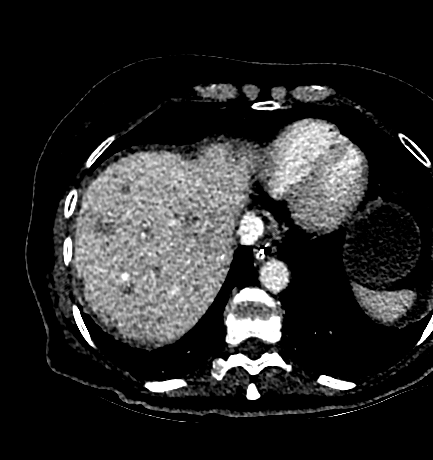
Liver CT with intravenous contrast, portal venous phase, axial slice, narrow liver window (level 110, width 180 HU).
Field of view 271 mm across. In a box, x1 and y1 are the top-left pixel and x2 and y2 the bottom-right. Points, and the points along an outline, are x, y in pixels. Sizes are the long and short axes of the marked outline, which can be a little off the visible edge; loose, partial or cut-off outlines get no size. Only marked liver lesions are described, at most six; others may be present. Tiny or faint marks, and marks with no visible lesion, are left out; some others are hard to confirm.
Findings: Three focal liver lesions are marked on this slice. (1) Hypoattenuating lesion in the liver, at (192, 221). This slice passes near its upper end. (2) Hypoattenuating focal lesion in the right hepatic lobe, at (104, 227). This slice passes near its upper end. (3) Hypoattenuating lesion, 0.4 cm, in the right liver lobe, within x1=123 y1=187 x2=128 y2=191. Lesion 3 is too small to characterize. Lesion 1 measures about 100 HU against about 120 HU in the liver around it.
Summary: Three liver lesions on this slice. All are hypoattenuating to the liver.